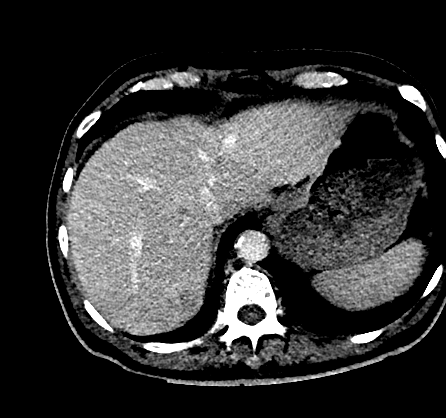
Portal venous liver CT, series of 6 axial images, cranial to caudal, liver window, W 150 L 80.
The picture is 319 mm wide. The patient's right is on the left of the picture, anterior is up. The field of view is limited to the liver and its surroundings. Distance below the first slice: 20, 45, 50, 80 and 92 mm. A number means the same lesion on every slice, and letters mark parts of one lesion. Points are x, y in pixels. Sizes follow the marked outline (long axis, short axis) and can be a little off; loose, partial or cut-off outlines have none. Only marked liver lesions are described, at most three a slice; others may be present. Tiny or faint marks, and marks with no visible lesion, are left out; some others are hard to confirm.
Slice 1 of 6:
Two focal liver lesions are marked on this slice. (1) 14 by 12 mm hypoattenuating focal lesion in the right hepatic lobe, toward the back, at (186, 298). (2) Hypoattenuating lesion, 5 mm, in the right hepatic lobe, at (183, 211). At this size, lesion 2 is too small to characterize. Lesion 1 is hypoattenuating to the liver parenchyma by about 20 HU (75 versus 95 HU).
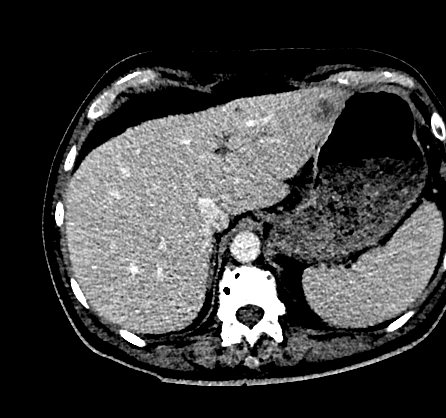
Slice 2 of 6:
(3) This slice shows a rounded hypoattenuating lesion in the left hepatic lobe, about 17 by 16 mm. It is hypoattenuating to the liver parenchyma by about 30 HU (60 versus 90 HU).
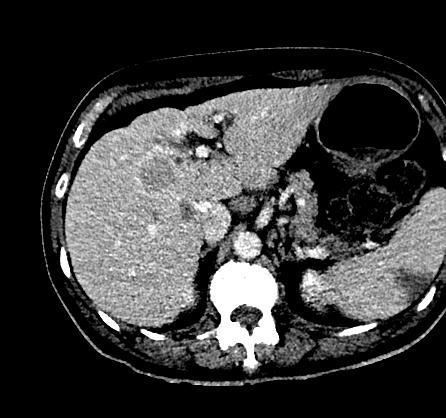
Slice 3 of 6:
Two marked liver lesions are seen on this slice. (4) Rounded mildly hypoattenuating focal lesion, 25 by 24 mm, in the liver, at (157, 174). (5) 13 by 10 mm hypoattenuating lesion in the liver, at (187, 211). Lesion 4 is hypoattenuating to the liver parenchyma by about 15 HU (90 versus 105 HU).
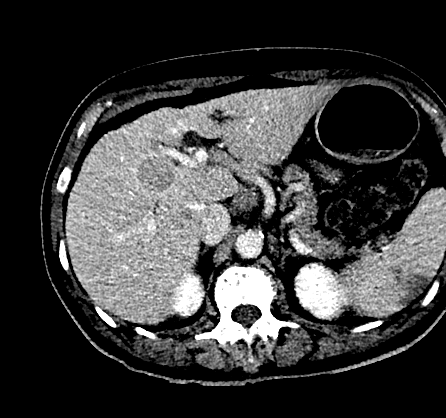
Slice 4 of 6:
Two focal liver lesions are marked on this slice. (4) 26 by 23 mm round slightly hypoattenuating focal lesion in the liver, at (155, 174). (5) Hypoattenuating focal lesion in the liver, at (187, 213). It is larger on the slices above. Lesion 4 measures about 90 HU against about 105 HU in the liver around it.
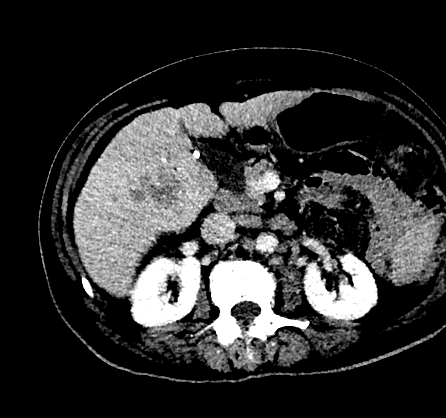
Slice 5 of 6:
(6) There is a hypoattenuating lesion mainly in the right lobe, measuring about 36 by 24 mm. Its attenuation is about 80 HU; the adjacent liver is about 110 HU.
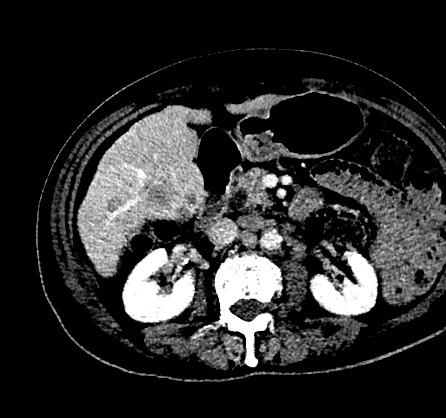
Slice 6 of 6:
Four focal liver lesions are marked on this slice. (6) Round hypoattenuating focal lesion, 22 by 20 mm, mostly in the right hepatic lobe, at (160, 195). (7) Oval hypoattenuating lesion, 12 by 9 mm, in the right hepatic lobe, at (114, 204). (8) Hypoattenuating lesion, 8 mm, in the right hepatic lobe, at (182, 212). Lesion 6 is hypoattenuating to the liver parenchyma by about 25 HU (85 versus 110 HU).
Conclusion: These slices show nine marked liver lesions in both lobes. The largest is 3.7 x 2.6 x 2.8 cm in extent (transverse x anteroposterior x craniocaudal), about 11 mL.